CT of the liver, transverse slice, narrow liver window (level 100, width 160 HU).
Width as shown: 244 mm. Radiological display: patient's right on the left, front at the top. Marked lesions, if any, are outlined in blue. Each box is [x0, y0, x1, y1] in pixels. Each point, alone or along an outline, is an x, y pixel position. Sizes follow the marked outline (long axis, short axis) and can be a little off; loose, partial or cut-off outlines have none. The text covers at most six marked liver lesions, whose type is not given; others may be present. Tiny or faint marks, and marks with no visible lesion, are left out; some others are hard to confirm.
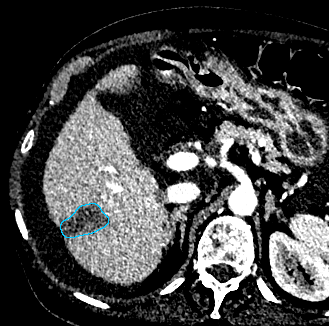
FINDINGS: A hypoattenuating lesion is seen in the right lobe, posteriorly; it measures about 35 x 21 mm on this slice. It measures about 65 HU against about 120 HU in the liver around it.
IMPRESSION: Hypoattenuating lesion, 3.5 cm, in the right lobe.